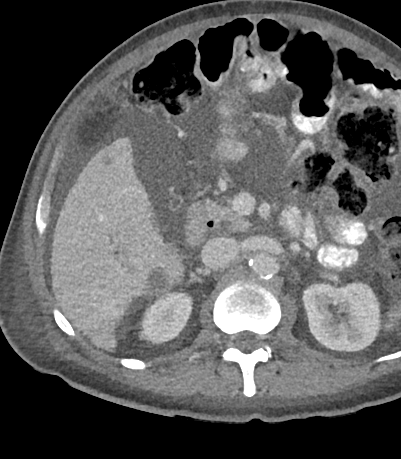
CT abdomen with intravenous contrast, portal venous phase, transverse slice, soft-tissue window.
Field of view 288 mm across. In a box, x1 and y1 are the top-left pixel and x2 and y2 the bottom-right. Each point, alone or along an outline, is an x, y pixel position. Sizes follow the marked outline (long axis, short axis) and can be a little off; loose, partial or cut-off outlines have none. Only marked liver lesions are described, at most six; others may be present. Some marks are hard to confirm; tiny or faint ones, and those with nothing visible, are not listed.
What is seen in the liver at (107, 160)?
Hypoattenuating focal lesion in the right lobe, anteriorly, about 0.7 cm.
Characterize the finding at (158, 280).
Rounded hypoattenuating, poorly enhancing focal lesion in the right liver lobe, about 1.8 x 1.6 cm. It is hypoattenuating to the liver parenchyma by about 65 HU (40 versus 105 HU).